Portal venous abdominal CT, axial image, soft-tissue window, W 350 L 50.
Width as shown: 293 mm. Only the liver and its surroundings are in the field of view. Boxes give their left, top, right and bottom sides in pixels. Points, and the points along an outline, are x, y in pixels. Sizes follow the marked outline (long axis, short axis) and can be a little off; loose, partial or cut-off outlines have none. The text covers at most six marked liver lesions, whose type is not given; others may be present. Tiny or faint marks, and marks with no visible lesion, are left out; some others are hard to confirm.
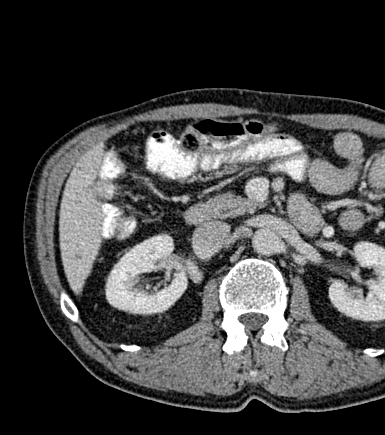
Description: There is a hypoattenuating lesion in the right liver lobe, measuring about 3 mm. At this size it is too small to characterize. Its outline runs through (77, 255) (79, 255) (80, 257) (77, 257).
Summary: Hypoattenuating lesion in the right liver lobe, up to 3 mm here.